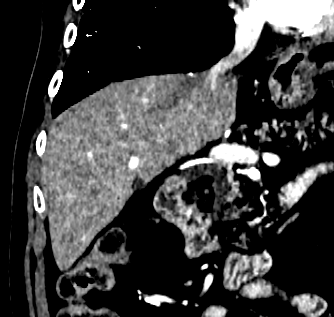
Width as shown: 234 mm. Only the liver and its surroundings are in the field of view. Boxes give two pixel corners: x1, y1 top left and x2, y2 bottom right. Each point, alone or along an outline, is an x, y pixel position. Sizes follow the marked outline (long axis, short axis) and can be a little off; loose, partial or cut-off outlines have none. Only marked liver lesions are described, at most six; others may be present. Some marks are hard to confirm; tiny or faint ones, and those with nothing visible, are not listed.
CT abdomen, coronal reconstruction, liver window.
There is a rounded hypoattenuating focal lesion in the right liver lobe, measuring about 1.0 x 0.9 cm. Its attenuation is about 15 HU; the adjacent liver is about 90 HU. It is well defined. Its edge follows 134,178 142,178 145,182 144,186 138,190 134,190 132,188 132,182.